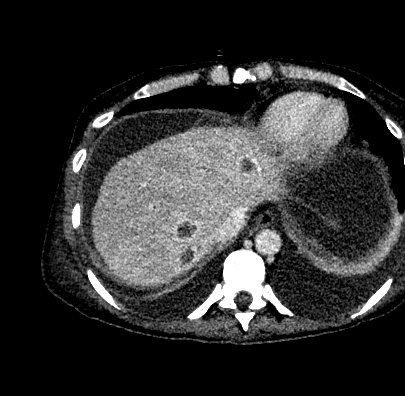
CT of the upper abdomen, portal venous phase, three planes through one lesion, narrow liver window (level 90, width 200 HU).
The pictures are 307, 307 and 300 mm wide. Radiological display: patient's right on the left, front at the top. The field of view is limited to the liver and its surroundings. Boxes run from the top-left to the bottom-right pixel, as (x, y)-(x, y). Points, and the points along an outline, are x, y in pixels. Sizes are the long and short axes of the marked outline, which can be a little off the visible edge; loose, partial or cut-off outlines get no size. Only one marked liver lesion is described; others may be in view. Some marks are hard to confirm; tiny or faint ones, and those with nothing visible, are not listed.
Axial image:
Poorly enhancing, hypoattenuating lesion in the right lobe, about 1.3 x 1.1 cm. It is hypoattenuating to the liver parenchyma by about 65 HU (50 versus 115 HU). It is well circumscribed. Its outline runs through (184, 223) (187, 223) (194, 227) (192, 234) (189, 236) (181, 236) (178, 233) (178, 227).
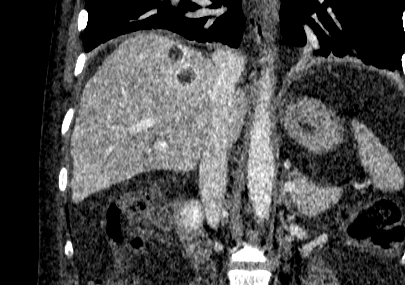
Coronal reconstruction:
1.3 x 1.2 cm. Outline: (185, 69) (192, 70) (194, 75) (192, 81) (188, 83) (183, 83) (178, 79) (178, 75) (182, 70).
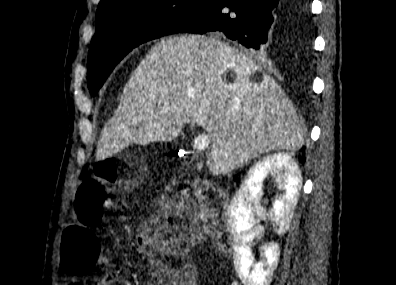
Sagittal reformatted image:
1.2 x 1.1 cm. Its outline runs through (228, 69) (233, 69) (236, 73) (235, 81) (232, 83) (226, 82) (223, 78) (223, 74).
Conclusion: The lesion spans 13 mm transverse, 11 mm anteroposterior and 12 mm craniocaudal, volume about 0.85 mL.